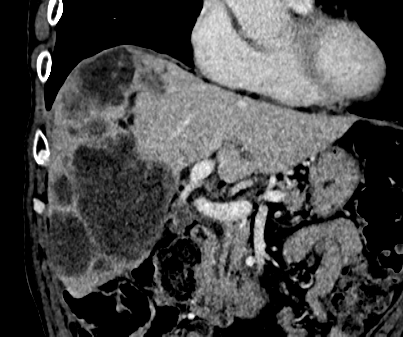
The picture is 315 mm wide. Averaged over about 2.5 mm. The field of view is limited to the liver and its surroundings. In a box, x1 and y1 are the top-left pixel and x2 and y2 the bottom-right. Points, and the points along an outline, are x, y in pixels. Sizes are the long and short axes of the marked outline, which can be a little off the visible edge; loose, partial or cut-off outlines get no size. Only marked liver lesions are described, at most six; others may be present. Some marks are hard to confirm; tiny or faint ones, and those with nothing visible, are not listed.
Portal venous liver CT, coronal reformat, liver window.
{"findings": "This plane shows two marked areas that join into one lesion outside it. (1a) Large poorly enhancing, hypoattenuating part in the right hepatic lobe, at (121, 202). (1b) Ovoid hypoattenuating part, 2.0 x 1.5 cm, mainly in the right lobe, within x1=142 y1=72 x2=162 y2=91.", "appearance": "Part 1a measures about 35 HU against about 80 HU in the liver around it. It may consist of adjoining lesions."}